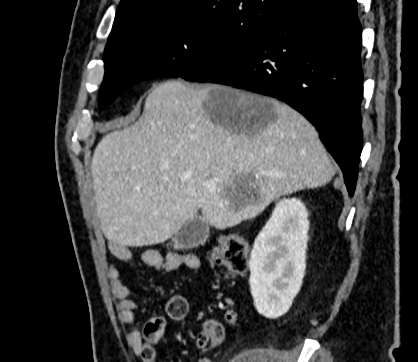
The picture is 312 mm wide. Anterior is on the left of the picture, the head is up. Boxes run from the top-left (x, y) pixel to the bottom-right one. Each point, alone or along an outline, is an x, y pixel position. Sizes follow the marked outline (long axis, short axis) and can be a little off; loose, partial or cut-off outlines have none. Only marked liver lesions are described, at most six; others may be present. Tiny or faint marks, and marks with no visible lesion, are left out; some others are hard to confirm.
CT of the liver, sagittal reconstruction, soft-tissue window.
FINDINGS: This plane shows two marked liver lesions. (1) 57 x 35 mm ovoid hypoattenuating mass in the right lobe, subcapsular, outline 213,87 237,88 238,90 252,92 253,94 270,99 273,103 277,115 276,120 257,136 234,136 222,126 214,124 209,120 204,112 203,102 207,96 208,91. (2) Rounded hypoattenuating lesion in the right lobe, at (243, 189). This plane passes near its edge. Lesion 1 is hypoattenuating to the liver parenchyma by about 65 HU (30 versus 95 HU). It is well circumscribed.
Impression: Multiple liver lesions in the right lobe, up to 5.7 cm here.